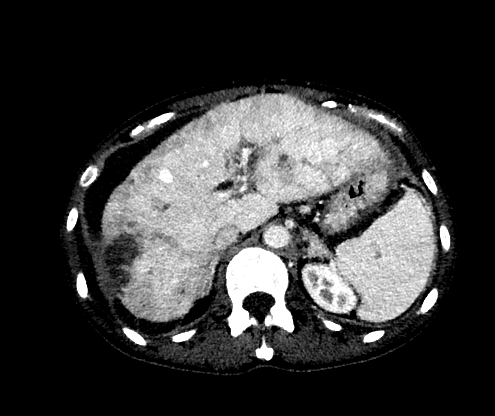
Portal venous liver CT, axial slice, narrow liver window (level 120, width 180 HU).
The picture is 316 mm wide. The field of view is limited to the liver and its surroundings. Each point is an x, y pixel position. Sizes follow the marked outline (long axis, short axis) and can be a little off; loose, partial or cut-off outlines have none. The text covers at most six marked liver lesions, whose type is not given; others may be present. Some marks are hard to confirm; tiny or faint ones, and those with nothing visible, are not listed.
- Findings: Two marked liver lesions are seen on this slice. (1) 37 by 22 mm ovoid hypoattenuating lesion in the right liver lobe, at (123, 249). (2) Hypoattenuating lesion in the liver, at (285, 166).
- Appearance: Lesion 1 is hypoattenuating to the liver parenchyma by about 90 HU (60 versus 150 HU).
- Impression: Multiple liver lesions.